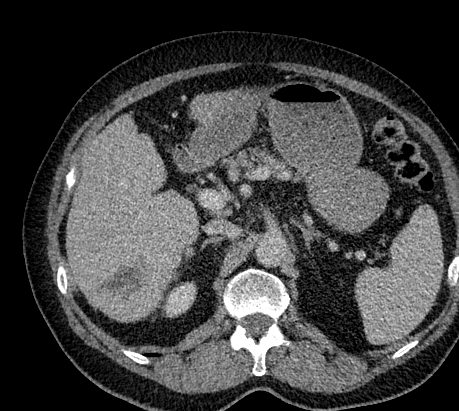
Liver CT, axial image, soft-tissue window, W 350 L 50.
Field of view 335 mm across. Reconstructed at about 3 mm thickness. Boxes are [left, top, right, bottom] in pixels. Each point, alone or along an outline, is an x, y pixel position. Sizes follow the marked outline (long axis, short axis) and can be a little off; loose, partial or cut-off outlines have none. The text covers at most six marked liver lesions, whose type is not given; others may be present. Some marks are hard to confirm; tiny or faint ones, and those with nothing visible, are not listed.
An ovoid hypoattenuating focal lesion is seen in the right hepatic lobe, posteriorly; it measures about 29 x 20 mm on this slice. It measures about 30 HU against about 80 HU in the liver around it. Outline: 134,266 139,267 143,274 142,284 138,289 126,295 112,294 106,289 106,283 113,277 116,272 123,267.